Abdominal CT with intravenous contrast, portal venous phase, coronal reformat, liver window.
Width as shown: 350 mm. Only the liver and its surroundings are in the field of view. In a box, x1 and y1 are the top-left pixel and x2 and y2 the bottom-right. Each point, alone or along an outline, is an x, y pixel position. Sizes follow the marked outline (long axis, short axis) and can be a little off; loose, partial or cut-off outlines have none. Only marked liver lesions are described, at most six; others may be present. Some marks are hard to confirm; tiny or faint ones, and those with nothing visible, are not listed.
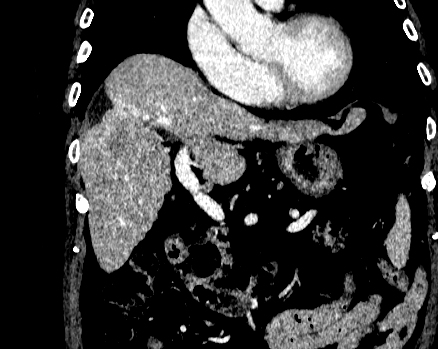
Findings: Faintly hypoattenuating lesion in the right hepatic lobe. It measures about 95 HU against about 110 HU in the liver around it. It lies at (128, 134).
Impression: Faintly hypoattenuating lesion in the right hepatic lobe.